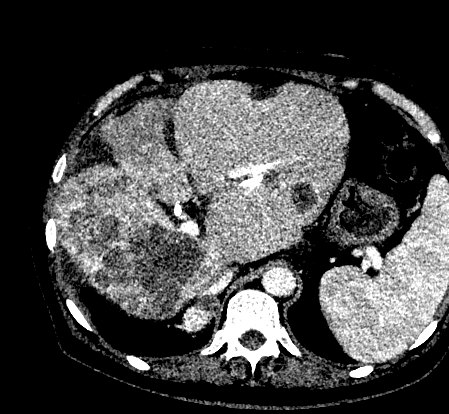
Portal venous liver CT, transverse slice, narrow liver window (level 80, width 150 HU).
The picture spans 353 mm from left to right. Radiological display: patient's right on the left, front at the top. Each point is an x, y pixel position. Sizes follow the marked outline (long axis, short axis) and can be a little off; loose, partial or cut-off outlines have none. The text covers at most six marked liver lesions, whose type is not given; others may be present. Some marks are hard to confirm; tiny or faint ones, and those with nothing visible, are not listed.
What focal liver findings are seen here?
There are four marked areas on this slice; they are parts of three liver lesions. (1a) Large hypoattenuating part, mainly in the right lobe, at (147, 267). (2) Rounded poorly enhancing, hypoattenuating lesion, 24 x 22 mm, in the left liver lobe, at (303, 197). (3) Hypoattenuating lesion, 19 x 12 mm, in the left liver lobe, subcapsular, at (261, 92). (1b) 9 x 7 mm hypoattenuating part in the liver, at (154, 190).
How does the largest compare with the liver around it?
Part 1a measures about 70 HU against about 100 HU in the liver around it. It is partially enhancing, ranging from about 35 to 115 HU.